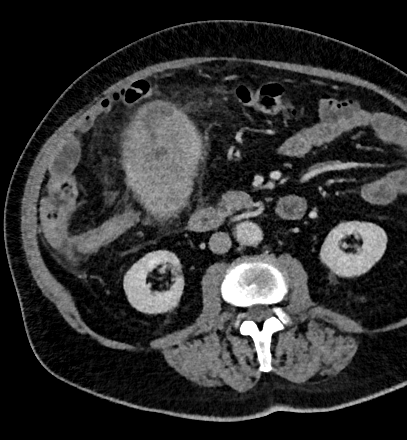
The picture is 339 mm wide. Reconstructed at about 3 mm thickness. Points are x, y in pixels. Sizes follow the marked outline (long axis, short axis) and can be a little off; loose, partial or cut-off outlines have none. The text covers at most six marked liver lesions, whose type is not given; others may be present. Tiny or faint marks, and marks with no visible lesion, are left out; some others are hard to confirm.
Portal venous liver CT, axial image, soft-tissue window, W 360 L 60.
{"findings": "There is a large lesion in the liver. This slice passes near its lower end.", "appearance": "It enhances only in part, measuring from about 30 to 90 HU.", "position": "(164, 149).", "impression": "Large lesion in the liver on this slice."}